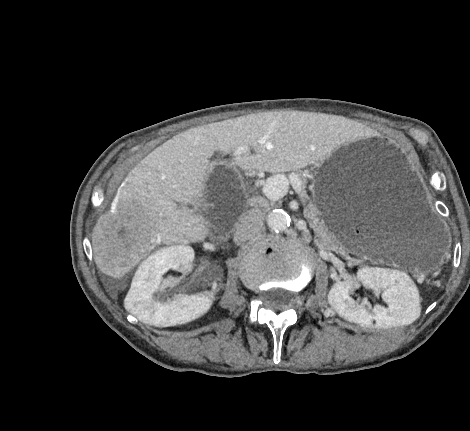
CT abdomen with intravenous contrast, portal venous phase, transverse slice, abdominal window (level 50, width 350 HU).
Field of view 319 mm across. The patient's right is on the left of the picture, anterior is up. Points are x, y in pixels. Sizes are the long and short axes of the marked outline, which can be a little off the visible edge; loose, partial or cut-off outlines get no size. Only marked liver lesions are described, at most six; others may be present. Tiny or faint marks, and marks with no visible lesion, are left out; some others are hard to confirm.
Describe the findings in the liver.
Oval hypoattenuating lesion in the right lobe, about 4.8 x 3.5 cm.
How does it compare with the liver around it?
It measures about 80 HU against about 110 HU in the liver around it.